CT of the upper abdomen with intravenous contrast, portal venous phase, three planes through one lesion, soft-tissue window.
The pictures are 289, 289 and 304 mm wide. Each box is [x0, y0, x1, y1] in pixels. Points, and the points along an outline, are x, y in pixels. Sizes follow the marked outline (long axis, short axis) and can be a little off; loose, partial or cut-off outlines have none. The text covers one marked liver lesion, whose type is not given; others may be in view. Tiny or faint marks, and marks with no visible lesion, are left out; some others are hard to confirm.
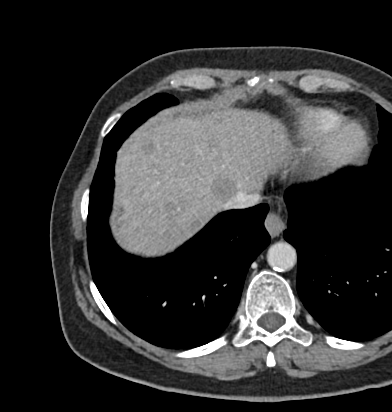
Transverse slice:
There is a hypoattenuating focal lesion in the liver, measuring about 20 x 18 mm. It measures about 70 HU against about 100 HU in the liver around it. It lies within [211, 176, 236, 201].
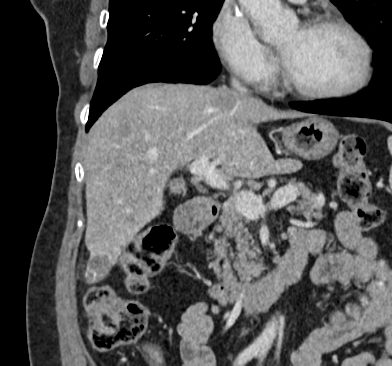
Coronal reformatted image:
19 x 17 mm. Location on the image: [211, 89, 235, 110].
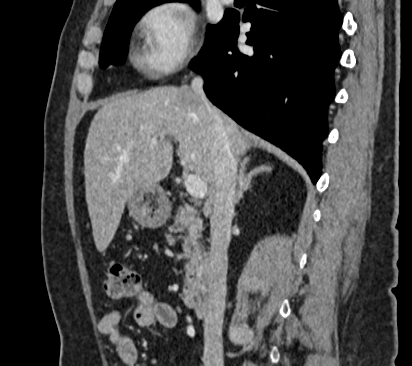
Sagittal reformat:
19 x 16 mm. Location on the image: [176, 89, 201, 110].
Impression: The lesion has a longest axial diameter of 20 mm over all slices, spans 16 mm from top to bottom and holds about 3 mL.